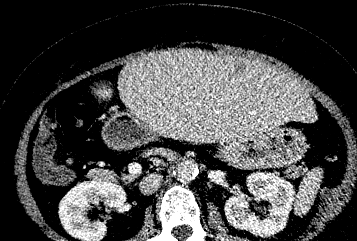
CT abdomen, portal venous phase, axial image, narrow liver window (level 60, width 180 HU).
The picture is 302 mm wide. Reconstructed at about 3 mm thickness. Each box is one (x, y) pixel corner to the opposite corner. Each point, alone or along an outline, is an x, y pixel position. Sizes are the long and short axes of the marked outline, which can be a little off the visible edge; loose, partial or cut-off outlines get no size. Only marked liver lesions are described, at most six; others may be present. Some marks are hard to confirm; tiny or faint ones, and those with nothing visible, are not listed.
FINDINGS: This slice shows a hypoattenuating focal lesion in the liver, about 8 mm. At this size it is too small to characterize. Its outline runs through 238,64 242,64 244,66 242,71 238,72 236,71 235,69.
IMPRESSION: Hypoattenuating focal lesion in the liver, up to 8 mm here.